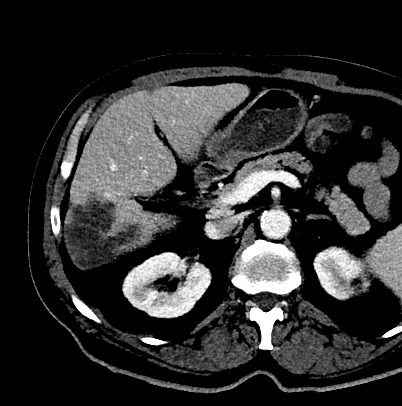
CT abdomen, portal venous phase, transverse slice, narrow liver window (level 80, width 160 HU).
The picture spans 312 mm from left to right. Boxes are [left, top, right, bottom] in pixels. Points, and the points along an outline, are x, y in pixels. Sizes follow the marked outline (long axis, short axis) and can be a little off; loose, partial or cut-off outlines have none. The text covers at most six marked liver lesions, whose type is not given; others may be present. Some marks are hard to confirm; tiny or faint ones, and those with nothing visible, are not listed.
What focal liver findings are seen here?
This slice shows a hypoattenuating, poorly enhancing lesion in the right liver lobe, subcapsular, about 61 x 56 mm.
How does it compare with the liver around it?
It measures about 35 HU against about 90 HU in the liver around it.
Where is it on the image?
Its edge follows 91,194 95,194 112,202 115,206 117,220 119,222 138,224 141,227 141,236 136,243 121,252 112,261 94,267 84,268 74,261 65,241 64,228 71,209 74,206 83,204.